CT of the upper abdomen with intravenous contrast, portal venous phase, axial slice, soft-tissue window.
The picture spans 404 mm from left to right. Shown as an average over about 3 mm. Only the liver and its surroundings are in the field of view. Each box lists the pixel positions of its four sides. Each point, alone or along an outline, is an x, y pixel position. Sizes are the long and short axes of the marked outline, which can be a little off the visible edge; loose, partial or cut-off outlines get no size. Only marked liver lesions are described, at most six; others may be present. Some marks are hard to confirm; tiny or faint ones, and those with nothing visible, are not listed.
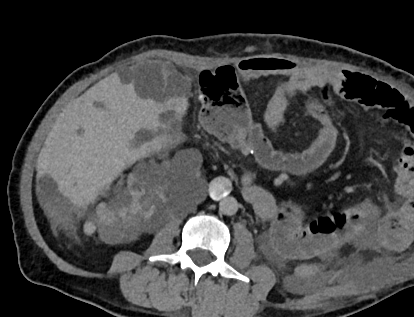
Description: There are six marked areas on this slice; they are parts of four liver lesions. (1a) Large hypoattenuating part mainly in the left lobe, at (150, 83). This slice passes near its lower end. (1b) Hypoattenuating part in the liver, at (144, 136). It is larger on the slices above. (2) Hypoattenuating focal lesion in the right hepatic lobe, at (48, 186). This slice passes near its lower end. (1c) Hypoattenuating part, in the left lobe, at (166, 117). This slice passes near its lower end. (3) Hypoattenuating focal lesion, in the right liver lobe, anteriorly, at (98, 104). This slice passes near its upper end. (4) Hypoattenuating lesion, 0.8 cm, in the right lobe, outline (79, 128) (83, 129) (83, 133) (80, 135) (77, 133) (77, 130). Part 1a is hypoattenuating to the liver parenchyma by about 65 HU (10 versus 75 HU).
Summary: Multiple liver lesions in both lobes. All are hypoattenuating to the liver.